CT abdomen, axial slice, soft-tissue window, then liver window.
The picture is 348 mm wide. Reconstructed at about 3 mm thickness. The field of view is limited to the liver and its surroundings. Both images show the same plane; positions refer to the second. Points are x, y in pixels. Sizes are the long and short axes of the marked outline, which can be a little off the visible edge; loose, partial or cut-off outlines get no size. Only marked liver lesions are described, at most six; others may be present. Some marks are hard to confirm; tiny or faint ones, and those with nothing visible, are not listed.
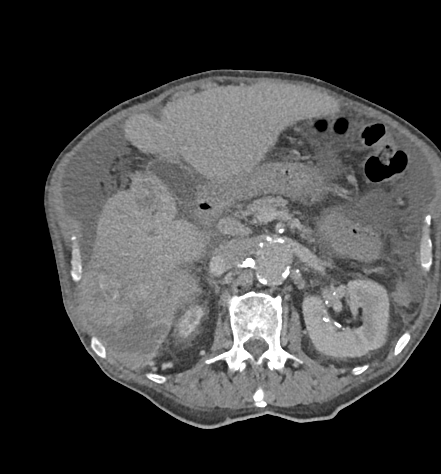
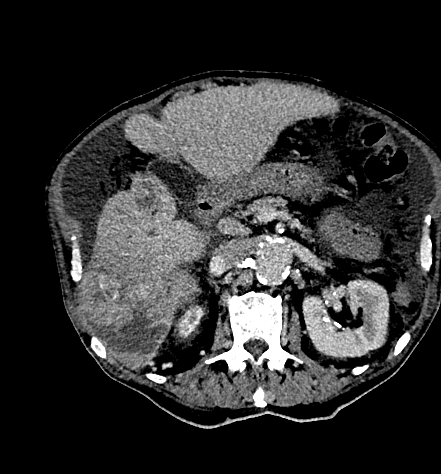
- Findings: Two focal liver lesions are marked on this slice. (1) Large faintly hypoattenuating lesion, in the right hepatic lobe, at (127, 283). It is larger on the slices above. (2) 24 by 22 mm round slightly hypoattenuating lesion mainly in the right lobe, at (147, 194).
- Appearance: Lesion 1 is hypoattenuating to the liver parenchyma by about 15 HU (45 versus 60 HU). Its outline is notched, as when neighboring lesions touch.
- Impression: Two liver lesions in the right lobe on this slice.